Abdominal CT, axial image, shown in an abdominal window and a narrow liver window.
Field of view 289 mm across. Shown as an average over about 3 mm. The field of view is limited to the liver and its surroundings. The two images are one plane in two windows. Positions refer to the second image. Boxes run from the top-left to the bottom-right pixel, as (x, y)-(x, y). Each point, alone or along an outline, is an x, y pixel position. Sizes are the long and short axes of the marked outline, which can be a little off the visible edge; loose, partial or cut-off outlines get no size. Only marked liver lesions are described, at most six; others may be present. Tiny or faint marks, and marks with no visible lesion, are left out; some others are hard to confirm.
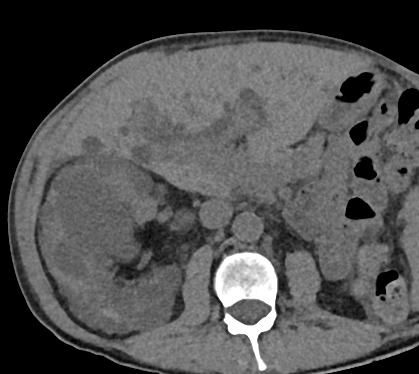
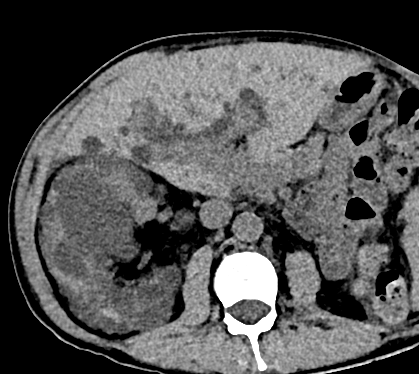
This slice shows two marked liver lesions. (1) Large hypoattenuating lesion in the liver, at (158, 137). (2) Round hypoattenuating focal lesion, 15 x 13 mm, in the right hepatic lobe, within (82, 136)-(102, 155).